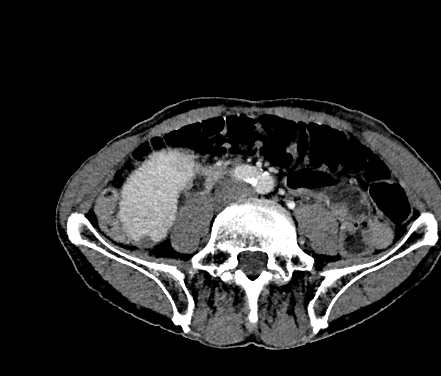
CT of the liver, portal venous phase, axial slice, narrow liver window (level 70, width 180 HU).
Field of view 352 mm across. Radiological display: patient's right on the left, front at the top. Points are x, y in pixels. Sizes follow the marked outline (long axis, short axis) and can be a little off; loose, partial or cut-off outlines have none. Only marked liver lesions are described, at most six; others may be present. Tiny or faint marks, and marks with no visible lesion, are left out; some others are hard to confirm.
{"findings": "A round hypoattenuating, poorly enhancing lesion is seen in the right hepatic lobe, toward the back; it measures about 1.1 x 1.0 cm on this slice.", "appearance": "Its attenuation is about 45 HU; the adjacent liver is about 100 HU.", "position": "(145, 242).", "impression": "Round hypoattenuating, poorly enhancing lesion in the right hepatic lobe, 1.1 cm on this slice."}